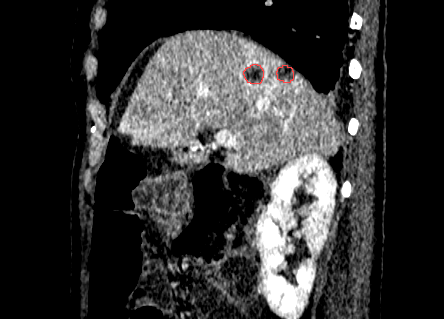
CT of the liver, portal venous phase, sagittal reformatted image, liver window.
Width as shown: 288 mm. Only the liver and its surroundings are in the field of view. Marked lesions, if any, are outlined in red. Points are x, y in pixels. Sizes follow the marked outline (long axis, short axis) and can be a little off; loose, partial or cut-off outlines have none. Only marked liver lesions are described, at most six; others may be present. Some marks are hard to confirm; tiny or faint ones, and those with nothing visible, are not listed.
Two marked liver lesions are seen on this plane. (1) Poorly enhancing, hypoattenuating focal lesion, 12 x 12 mm, in the liver, at (254, 74). (2) 11 x 10 mm rounded hypoattenuating, poorly enhancing focal lesion in the liver, subcapsular, at (286, 74). Lesion 1 is hypoattenuating to the liver parenchyma by about 80 HU (45 versus 125 HU).